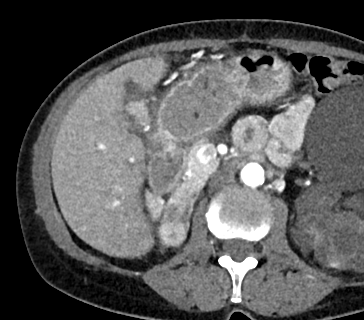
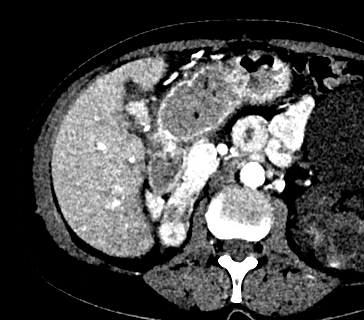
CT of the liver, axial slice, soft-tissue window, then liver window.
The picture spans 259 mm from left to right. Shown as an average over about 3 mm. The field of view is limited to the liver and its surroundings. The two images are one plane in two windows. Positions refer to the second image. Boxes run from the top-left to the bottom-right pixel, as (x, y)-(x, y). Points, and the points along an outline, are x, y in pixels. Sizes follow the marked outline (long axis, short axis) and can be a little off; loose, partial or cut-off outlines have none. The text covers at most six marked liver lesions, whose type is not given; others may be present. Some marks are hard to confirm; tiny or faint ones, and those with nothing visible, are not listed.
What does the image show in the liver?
There is a hypoattenuating focal lesion in the liver.
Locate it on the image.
It lies at (134, 87).